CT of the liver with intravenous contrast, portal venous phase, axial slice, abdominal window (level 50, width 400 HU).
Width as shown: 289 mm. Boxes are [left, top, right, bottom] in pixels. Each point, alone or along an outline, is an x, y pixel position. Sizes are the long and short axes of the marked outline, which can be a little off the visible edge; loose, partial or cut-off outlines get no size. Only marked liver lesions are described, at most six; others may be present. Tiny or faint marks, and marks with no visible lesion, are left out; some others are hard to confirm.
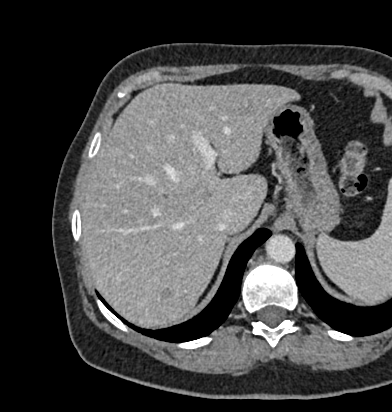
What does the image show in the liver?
This slice shows a hypoattenuating focal lesion in the right hepatic lobe, posteriorly, about 9 mm. It is too small to characterize.
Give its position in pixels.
Its outline runs through 164,289 170,290 172,292 171,296 167,298 162,297 161,292.